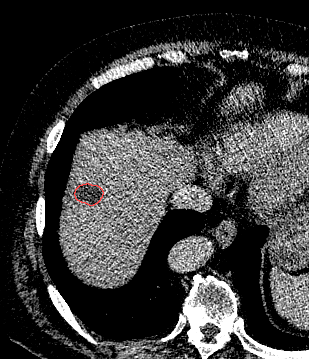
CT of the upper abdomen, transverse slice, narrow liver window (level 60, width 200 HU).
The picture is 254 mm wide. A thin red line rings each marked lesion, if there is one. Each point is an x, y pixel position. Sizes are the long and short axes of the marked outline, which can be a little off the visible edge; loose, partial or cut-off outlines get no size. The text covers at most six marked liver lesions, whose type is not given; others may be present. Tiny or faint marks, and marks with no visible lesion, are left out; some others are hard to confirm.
{"findings": "This slice shows an ovoid hypoattenuating lesion in the right lobe, about 23 by 17 mm.", "appearance": "It measures about 10 HU against about 65 HU in the liver around it.", "impression": "Ovoid hypoattenuating lesion in the right lobe, 2.3 cm on this slice."}